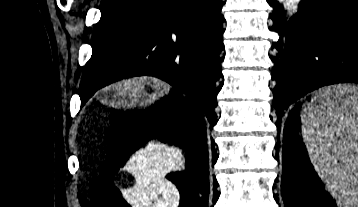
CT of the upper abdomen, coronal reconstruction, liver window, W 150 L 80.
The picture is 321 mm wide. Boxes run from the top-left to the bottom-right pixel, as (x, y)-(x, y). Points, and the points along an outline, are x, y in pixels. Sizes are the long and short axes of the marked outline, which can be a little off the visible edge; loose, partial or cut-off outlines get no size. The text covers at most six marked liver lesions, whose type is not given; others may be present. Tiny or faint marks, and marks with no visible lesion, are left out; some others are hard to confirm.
Description: This plane shows two marked liver lesions. (1) Rounded hypoattenuating focal lesion, 1.2 x 1.1 cm, in the right liver lobe, outline (148, 81) (153, 85) (154, 88) (153, 92) (150, 94) (145, 93) (143, 89) (143, 86). (2) Hypoattenuating lesion in the right hepatic lobe, at (112, 92). Lesion 1 measures about 25 HU against about 75 HU in the liver around it.
Impression: Two liver lesions in the right lobe, the largest 1.2 cm on this plane.